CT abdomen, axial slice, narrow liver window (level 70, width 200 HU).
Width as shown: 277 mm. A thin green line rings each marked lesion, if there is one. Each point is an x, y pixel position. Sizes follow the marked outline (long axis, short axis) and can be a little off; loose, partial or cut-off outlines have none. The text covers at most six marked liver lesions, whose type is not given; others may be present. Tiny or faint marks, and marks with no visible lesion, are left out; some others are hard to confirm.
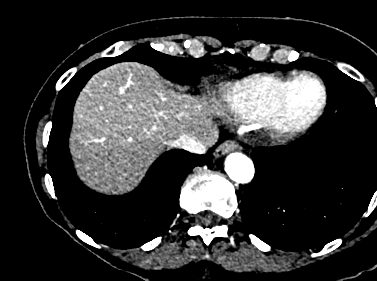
- Findings: No marked lesion here.